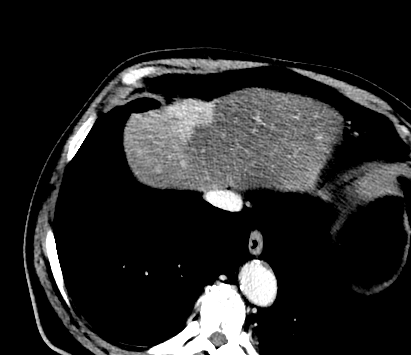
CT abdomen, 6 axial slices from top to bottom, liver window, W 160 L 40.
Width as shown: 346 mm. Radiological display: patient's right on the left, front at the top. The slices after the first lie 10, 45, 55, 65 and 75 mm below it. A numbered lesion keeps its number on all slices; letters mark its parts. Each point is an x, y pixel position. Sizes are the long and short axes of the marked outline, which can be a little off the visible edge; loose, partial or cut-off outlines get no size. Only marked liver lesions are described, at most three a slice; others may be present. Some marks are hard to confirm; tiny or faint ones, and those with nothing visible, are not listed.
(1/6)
(1) This slice shows a mass in the left hepatic lobe. Position: (205, 138).
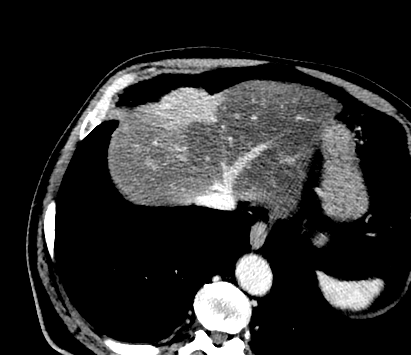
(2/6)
(1) A mass lesion is seen in the left liver lobe. Position: (203, 140).
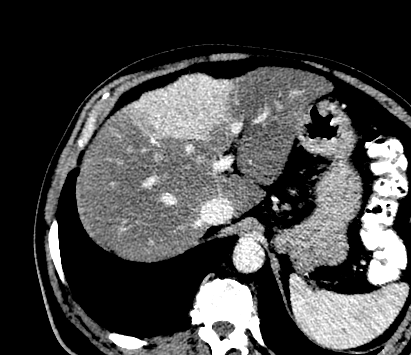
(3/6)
(2) There is a lesion in the left liver lobe, subcapsular. It lies at (196, 97).
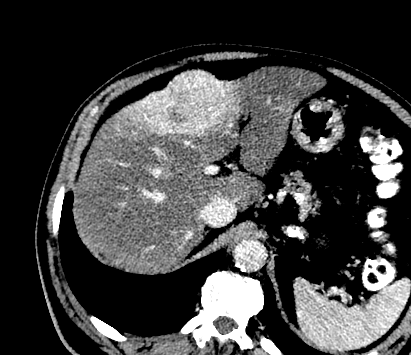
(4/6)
(2) This slice shows a lesion in the left liver lobe, subcapsular, about 52 by 44 mm.
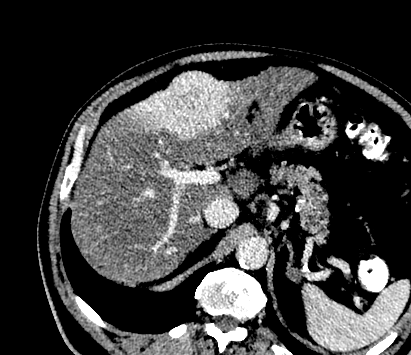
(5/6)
(2) There is a mass lesion in the left hepatic lobe. Location on the image: (193, 95).
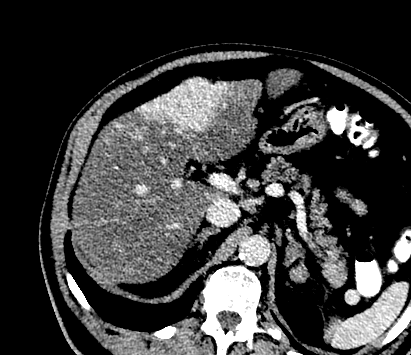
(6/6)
(2) Mass in the left hepatic lobe. Position: (193, 95).
Summary: Two marked liver lesions are seen on these slices in the left lobe.